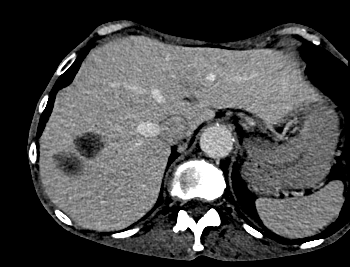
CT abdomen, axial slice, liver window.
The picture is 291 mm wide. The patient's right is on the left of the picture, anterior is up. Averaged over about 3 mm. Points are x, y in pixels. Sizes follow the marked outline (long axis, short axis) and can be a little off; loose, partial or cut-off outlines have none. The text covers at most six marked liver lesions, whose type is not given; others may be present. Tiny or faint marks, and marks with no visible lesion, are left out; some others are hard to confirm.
- Findings: Hypoattenuating lesion in the right lobe, about 44 x 23 mm overall.
- Appearance: It measures about 50 HU against about 95 HU in the liver around it. It may consist of adjoining lesions.
- Impression: Hypoattenuating lesion in the right lobe, 4.4 cm on this slice.